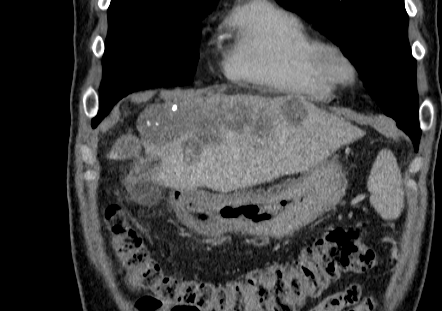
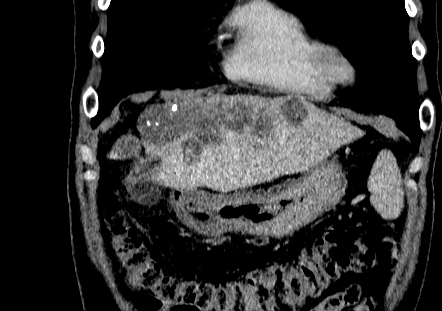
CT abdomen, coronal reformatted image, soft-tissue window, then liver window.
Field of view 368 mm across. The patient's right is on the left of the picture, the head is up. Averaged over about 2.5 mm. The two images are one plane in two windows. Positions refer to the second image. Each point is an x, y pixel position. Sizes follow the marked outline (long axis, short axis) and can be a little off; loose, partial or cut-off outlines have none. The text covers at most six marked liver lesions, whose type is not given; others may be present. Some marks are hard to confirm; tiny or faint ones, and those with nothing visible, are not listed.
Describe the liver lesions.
This plane shows three marked areas that join into one lesion outside it. (1a) Large hypoattenuating part, in the liver, at (197, 129). (1b) 2.2 x 1.6 cm hypoattenuating part in the right hepatic lobe, subcapsular, at (128, 146). (1c) Hypoattenuating part in the right lobe, at (149, 166).
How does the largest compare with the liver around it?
Part 1a's attenuation is about 40 HU; the adjacent liver is about 80 HU. It may consist of adjoining lesions. A markedly hyperattenuating focus of over 500 HU lies within it.